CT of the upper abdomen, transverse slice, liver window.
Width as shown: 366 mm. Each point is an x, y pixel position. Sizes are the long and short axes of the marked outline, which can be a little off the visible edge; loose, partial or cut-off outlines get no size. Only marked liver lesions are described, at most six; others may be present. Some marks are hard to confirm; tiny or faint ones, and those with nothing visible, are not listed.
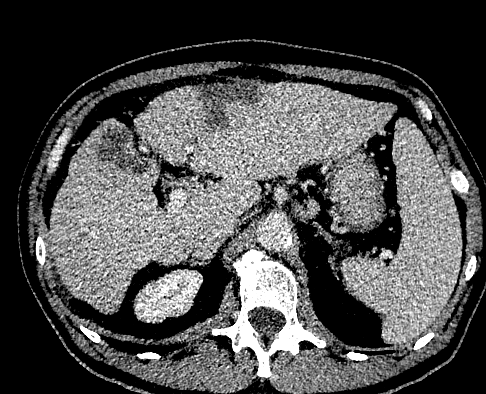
This slice shows two marked areas that join into one lesion outside it. (1a) Hypoattenuating part, 48 x 31 mm, in the right lobe, at (114, 146). (1b) Hypoattenuating part, 52 x 31 mm overall, mostly in the left hepatic lobe, subcapsular, at (215, 98). Part 1a measures about 40 HU against about 70 HU in the liver around it.